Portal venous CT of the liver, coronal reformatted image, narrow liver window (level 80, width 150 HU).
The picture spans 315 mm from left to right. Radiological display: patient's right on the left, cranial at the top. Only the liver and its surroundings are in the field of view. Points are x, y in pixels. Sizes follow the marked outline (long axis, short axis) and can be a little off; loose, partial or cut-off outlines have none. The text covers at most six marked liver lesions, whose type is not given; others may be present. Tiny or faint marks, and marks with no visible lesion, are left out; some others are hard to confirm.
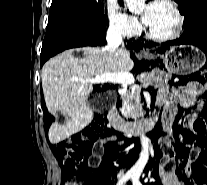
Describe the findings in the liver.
This plane shows at least two marked liver lesions. (1) Hypoattenuating focal lesion in the right lobe, abutting the liver capsule, at (79, 53). (2) 2.4 x 1.7 cm oval poorly enhancing, hypoattenuating lesion in the right hepatic lobe, at (60, 118).
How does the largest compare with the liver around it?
Lesion 1 is hypoattenuating to the liver parenchyma by about 50 HU (60 versus 110 HU). It is partially enhancing, ranging from about 35 to 100 HU.